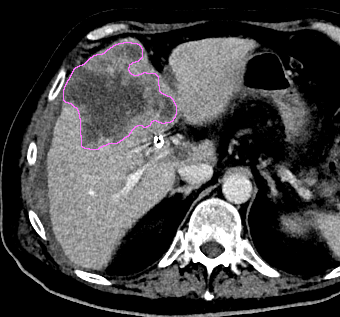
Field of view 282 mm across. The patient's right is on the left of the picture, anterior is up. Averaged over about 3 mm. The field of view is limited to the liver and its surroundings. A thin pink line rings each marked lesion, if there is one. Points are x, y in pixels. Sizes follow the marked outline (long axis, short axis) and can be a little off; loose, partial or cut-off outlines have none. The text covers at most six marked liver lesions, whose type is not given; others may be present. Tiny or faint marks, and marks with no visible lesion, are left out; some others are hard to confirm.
Portal venous liver CT, axial image, liver window.
Lobulated hypoattenuating, poorly enhancing mass in the liver, about 96 x 90 mm overall. Its attenuation is about 40 HU; the adjacent liver is about 90 HU. Its outline is notched, as when neighboring lesions touch.